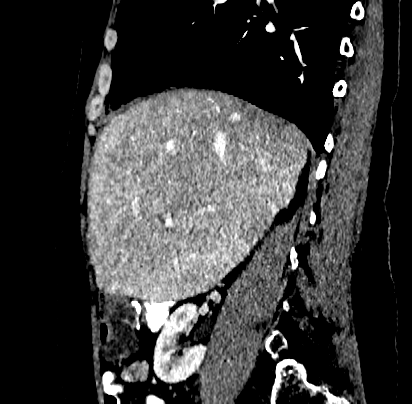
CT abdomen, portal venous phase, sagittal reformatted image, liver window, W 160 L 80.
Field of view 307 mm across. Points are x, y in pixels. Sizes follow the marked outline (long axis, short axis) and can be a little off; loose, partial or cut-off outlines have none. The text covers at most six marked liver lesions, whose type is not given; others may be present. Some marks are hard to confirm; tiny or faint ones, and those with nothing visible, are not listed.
Findings: Round faintly hypoattenuating focal lesion mainly in the left lobe, about 2.0 x 1.8 cm. It is hypoattenuating to the liver parenchyma by about 15 HU (85 versus 100 HU). Location on the image: (120, 157).
IMPRESSION: Round faintly hypoattenuating focal lesion mainly in the left lobe, up to 2.0 cm here.